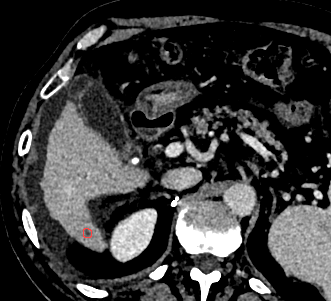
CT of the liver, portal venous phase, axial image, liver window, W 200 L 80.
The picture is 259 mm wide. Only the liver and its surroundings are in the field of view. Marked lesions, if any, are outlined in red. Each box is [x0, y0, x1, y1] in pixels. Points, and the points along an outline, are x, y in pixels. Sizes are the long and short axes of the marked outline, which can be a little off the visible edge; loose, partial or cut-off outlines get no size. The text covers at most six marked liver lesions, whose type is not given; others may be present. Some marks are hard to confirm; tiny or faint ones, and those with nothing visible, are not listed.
There is a hypoattenuating lesion in the right liver lobe, posteriorly, measuring about 0.7 cm. It is too small to characterize.